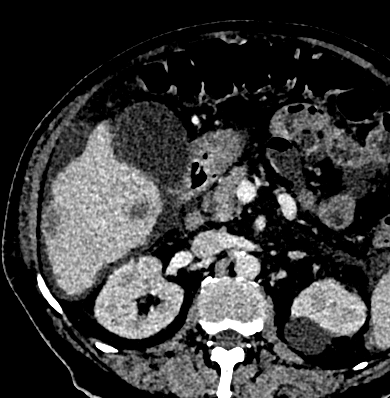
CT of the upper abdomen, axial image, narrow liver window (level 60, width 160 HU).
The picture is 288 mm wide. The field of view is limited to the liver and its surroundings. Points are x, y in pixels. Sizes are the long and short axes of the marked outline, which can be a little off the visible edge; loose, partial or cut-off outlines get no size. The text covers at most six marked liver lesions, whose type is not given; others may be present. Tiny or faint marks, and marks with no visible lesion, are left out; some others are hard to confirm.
Description: Two marked liver lesions are seen on this slice. (1) 20 by 12 mm ovoid hypoattenuating focal lesion in the right hepatic lobe, at (51, 218). (2) Hypoattenuating lesion in the right hepatic lobe, at (141, 210). It is larger on the slices above. Lesion 1 is hypoattenuating to the liver parenchyma by about 35 HU (45 versus 80 HU).
Conclusion: Multiple liver lesions in the right lobe, up to 2.0 cm here.